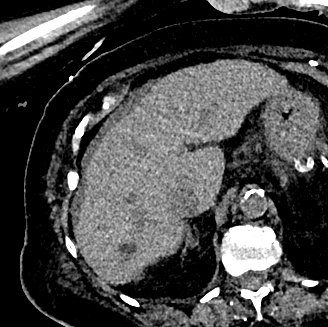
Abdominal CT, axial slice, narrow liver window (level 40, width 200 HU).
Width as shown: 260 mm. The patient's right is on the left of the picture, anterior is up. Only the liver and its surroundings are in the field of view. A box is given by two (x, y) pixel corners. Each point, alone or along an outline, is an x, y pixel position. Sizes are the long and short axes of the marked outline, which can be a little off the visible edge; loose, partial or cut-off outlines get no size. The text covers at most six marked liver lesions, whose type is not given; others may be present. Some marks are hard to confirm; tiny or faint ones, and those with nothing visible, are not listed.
Findings: This slice shows a hypoattenuating lesion in the right liver lobe, posteriorly, about 16 x 14 mm. It is hypoattenuating to the liver parenchyma by about 40 HU (10 versus 50 HU). It lies within (119, 242)-(136, 260).
Impression: Hypoattenuating lesion in the right liver lobe, 1.6 cm on this slice.